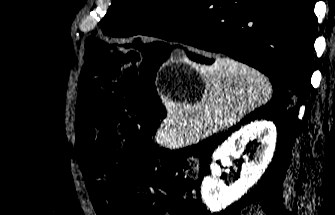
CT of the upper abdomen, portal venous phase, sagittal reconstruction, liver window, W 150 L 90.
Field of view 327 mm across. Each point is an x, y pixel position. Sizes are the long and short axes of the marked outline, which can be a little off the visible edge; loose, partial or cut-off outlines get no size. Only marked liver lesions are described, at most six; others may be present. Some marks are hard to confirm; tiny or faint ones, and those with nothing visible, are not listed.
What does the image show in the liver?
This plane shows a hypoattenuating mass lesion in the liver, abutting the liver capsule, about 5.5 x 4.4 cm.
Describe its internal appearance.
It is hypoattenuating to the liver parenchyma by about 70 HU (30 versus 100 HU).